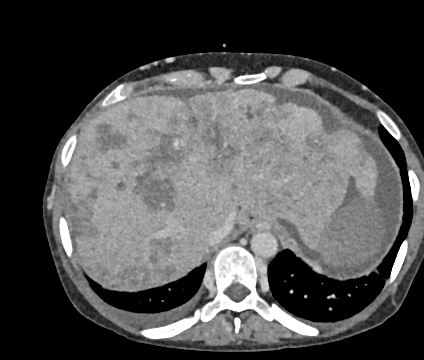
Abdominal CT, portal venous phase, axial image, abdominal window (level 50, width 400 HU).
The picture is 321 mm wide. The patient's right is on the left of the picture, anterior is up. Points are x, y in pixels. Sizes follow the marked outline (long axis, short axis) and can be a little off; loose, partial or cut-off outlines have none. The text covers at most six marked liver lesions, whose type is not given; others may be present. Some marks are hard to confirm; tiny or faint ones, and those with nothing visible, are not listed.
This slice shows at least ten marked areas, which belong to at least five liver lesions. (1a) Large hypoattenuating part in the liver, at (225, 142). (1b) Large hypoattenuating part in the right hepatic lobe, subcapsular, at (142, 275). (1c) Hypoattenuating part in the left lobe, at (320, 143). (2) Hypoattenuating, poorly enhancing lesion, 27 x 21 mm, in the right hepatic lobe, at (107, 138). (1d) Hypoattenuating part in the right lobe, at (85, 226). (1e) Hypoattenuating part, 8 x 6 mm, in the right liver lobe, at (121, 185). Part 1a measures about 80 HU against about 100 HU in the liver around it. It shows heterogeneous contrast enhancement, from about 40 to 105 HU. It could be a cluster of lesions or two adjacent lesions that have merged.